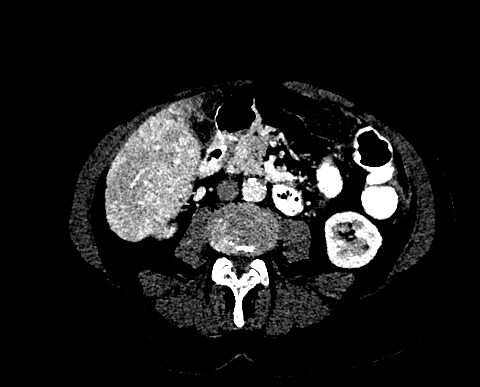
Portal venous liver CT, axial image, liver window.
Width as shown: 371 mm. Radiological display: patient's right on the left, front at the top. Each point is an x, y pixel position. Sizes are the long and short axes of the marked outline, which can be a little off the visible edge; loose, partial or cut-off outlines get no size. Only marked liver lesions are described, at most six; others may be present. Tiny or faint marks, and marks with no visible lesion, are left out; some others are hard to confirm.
{"findings": "This slice shows a hypoattenuating lesion in the liver. This slice passes near its lower end.", "appearance": "It is hypoattenuating to the liver parenchyma by about 20 HU (110 versus 130 HU).", "position": "(170, 135).", "impression": "Hypoattenuating lesion in the liver on this slice."}